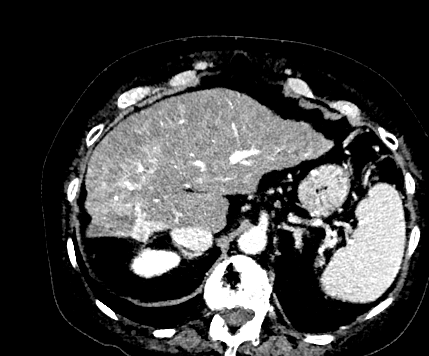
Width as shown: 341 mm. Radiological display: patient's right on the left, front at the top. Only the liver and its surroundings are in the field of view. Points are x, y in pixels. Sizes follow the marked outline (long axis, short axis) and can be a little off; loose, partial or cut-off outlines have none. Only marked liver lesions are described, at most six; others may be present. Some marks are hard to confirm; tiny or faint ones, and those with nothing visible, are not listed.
CT abdomen, transverse slice, liver window.
{"findings": "This slice shows a hypoattenuating focal lesion in the liver.", "appearance": "It is hypoattenuating to the liver parenchyma by about 30 HU (45 versus 75 HU).", "position": "It lies at (125, 222).", "impression": "Hypoattenuating focal lesion in the liver on this slice."}